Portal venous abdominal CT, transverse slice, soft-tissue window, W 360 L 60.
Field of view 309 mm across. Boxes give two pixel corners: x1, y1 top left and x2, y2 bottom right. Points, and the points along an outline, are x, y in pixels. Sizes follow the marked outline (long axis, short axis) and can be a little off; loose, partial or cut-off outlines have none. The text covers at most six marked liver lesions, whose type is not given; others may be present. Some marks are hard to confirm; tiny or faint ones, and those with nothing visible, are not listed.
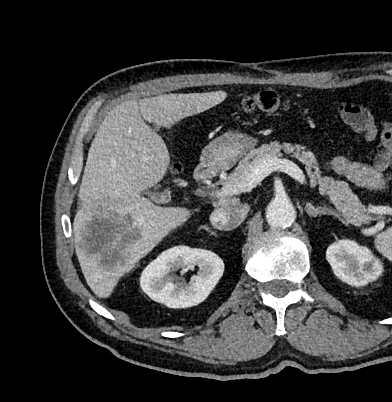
Hypoattenuating mass lesion in the right hepatic lobe, about 5.8 x 4.9 cm. It is hypoattenuating to the liver parenchyma by about 60 HU (55 versus 115 HU). It is partially enhancing, ranging from about 25 to 95 HU. Its bounding box is x1=79 y1=198 x2=140 y2=270.